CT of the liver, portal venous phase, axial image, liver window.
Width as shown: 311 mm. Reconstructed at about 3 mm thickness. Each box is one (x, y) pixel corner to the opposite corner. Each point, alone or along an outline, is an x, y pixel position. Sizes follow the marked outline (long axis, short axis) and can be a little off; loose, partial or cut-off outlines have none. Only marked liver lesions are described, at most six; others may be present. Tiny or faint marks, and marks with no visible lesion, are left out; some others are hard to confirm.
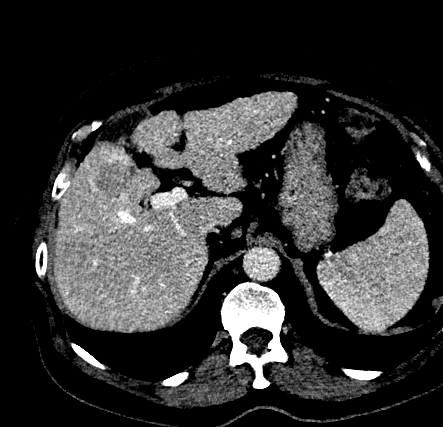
Findings: A hypoattenuating lesion is seen in the right lobe; it measures about 27 x 22 mm on this slice. It is hypoattenuating to the liver parenchyma by about 20 HU (100 versus 120 HU). Its outline runs through 114,163 128,167 132,172 129,176 126,187 123,190 116,195 108,195 97,186 96,177 102,167.
IMPRESSION: Hypoattenuating lesion in the right lobe, 2.7 cm on this slice.